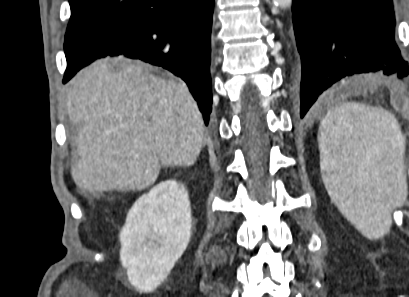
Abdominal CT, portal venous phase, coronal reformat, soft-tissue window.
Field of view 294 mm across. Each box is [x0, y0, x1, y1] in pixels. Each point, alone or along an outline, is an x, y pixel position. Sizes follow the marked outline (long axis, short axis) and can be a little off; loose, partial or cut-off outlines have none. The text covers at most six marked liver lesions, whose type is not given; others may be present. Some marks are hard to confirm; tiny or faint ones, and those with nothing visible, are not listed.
- Findings: This plane shows a poorly enhancing, hypoattenuating focal lesion in the right liver lobe.
- Appearance: Its attenuation is about 50 HU; the adjacent liver is about 90 HU.
- Position: It lies at (119, 66).
- Impression: Poorly enhancing, hypoattenuating focal lesion in the right liver lobe.